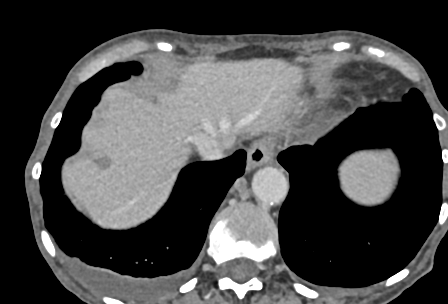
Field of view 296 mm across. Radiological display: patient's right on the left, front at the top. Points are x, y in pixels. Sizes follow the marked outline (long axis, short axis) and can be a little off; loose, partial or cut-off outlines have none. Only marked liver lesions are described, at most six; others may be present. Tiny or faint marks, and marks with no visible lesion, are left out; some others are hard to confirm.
Portal venous CT of the liver, axial image, soft-tissue window.
Hypoattenuating, poorly enhancing lesion in the right hepatic lobe, about 1.3 x 1.1 cm. Its attenuation is about 50 HU; the adjacent liver is about 100 HU. Position: (102, 161).